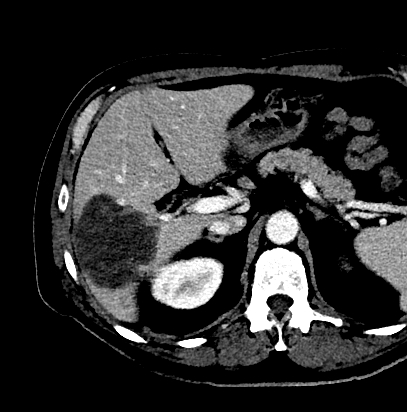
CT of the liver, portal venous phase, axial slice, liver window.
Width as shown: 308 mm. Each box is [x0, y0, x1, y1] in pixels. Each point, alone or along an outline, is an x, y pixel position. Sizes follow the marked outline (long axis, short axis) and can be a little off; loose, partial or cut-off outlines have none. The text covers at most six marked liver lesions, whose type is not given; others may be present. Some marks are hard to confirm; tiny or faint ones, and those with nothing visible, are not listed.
- Findings: There is a large hypoattenuating lesion in the right liver lobe.
- Appearance: Its attenuation is about 30 HU; the adjacent liver is about 90 HU. Its margin is well defined.
- Position: (111, 243).
- Impression: Large hypoattenuating lesion in the right liver lobe.